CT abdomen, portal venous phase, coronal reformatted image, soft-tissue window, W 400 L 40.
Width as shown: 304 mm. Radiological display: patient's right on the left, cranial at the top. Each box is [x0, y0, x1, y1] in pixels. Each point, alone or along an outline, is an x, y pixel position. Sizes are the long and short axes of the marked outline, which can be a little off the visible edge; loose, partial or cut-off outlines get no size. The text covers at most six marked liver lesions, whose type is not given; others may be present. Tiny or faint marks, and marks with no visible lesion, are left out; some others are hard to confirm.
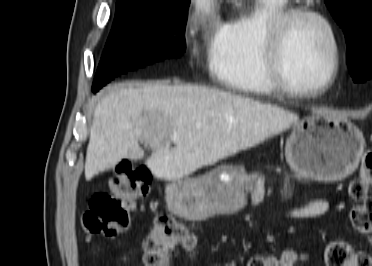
FINDINGS: This plane shows a hypoattenuating lesion mainly in the right lobe, about 34 by 34 mm. It measures about 85 HU against about 115 HU in the liver around it. Outline: 142,110 165,110 165,112 168,113 169,116 173,116 172,137 170,138 168,143 164,143 163,146 147,146 146,143 141,143 134,126 135,122 138,121.
IMPRESSION: Hypoattenuating lesion mainly in the right lobe, 3.4 cm on this plane.